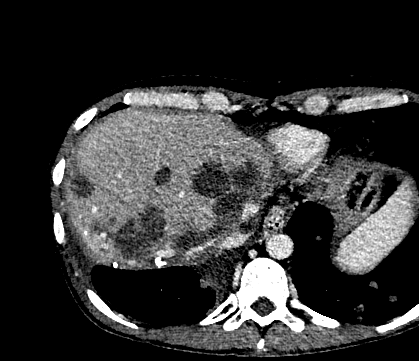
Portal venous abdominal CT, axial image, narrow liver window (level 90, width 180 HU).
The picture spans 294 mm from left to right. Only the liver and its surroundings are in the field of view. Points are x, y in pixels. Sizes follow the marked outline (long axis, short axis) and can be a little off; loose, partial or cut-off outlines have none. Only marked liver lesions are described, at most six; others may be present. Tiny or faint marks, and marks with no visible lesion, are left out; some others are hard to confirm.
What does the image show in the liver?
This slice shows five marked areas, which belong to four liver lesions. (1a) 51 by 41 mm hypoattenuating, poorly enhancing part in the liver, at (231, 188). (1b) 45 by 39 mm hypoattenuating, poorly enhancing part in the right lobe, toward the back, at (139, 238). (2) Poorly enhancing, hypoattenuating lesion in the right liver lobe, posteriorly, at (188, 237). (3) 18 by 16 mm hypoattenuating, poorly enhancing lesion in the right hepatic lobe, at (81, 187). (4) Hypoattenuating lesion, 14 by 11 mm, in the right lobe, at (163, 175).
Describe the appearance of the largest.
Part 1a is hypoattenuating to the liver parenchyma by about 50 HU (40 versus 90 HU).